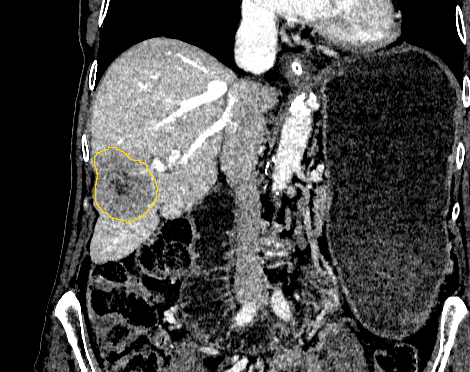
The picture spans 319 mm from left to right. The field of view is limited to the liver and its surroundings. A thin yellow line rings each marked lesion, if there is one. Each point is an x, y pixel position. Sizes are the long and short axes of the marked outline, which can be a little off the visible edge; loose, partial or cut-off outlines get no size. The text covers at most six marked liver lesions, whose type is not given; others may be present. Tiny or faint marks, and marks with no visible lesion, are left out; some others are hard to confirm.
CT of the upper abdomen with intravenous contrast, portal venous phase, coronal reformatted image, liver window.
Findings: A hypoattenuating lesion is seen in the right lobe; it measures about 52 by 41 mm on this plane. It is hypoattenuating to the liver parenchyma by about 25 HU (80 versus 105 HU).
IMPRESSION: Hypoattenuating lesion, 5.2 cm, in the right lobe.